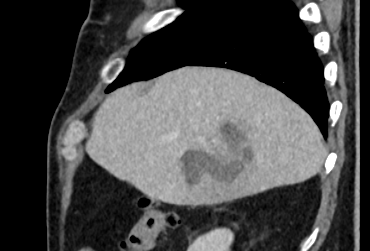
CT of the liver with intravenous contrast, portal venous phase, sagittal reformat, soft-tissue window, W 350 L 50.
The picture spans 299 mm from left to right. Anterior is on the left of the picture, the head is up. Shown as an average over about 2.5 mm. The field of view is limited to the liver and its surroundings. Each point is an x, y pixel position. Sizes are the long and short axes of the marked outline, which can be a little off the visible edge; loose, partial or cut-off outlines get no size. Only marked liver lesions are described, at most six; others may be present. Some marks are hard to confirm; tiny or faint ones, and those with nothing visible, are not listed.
Findings: Large hypoattenuating mass in the right hepatic lobe. It measures about 50 HU against about 100 HU in the liver around it. It enhances only in part, measuring from about 25 to 85 HU. Its outline is notched, as when neighboring lesions touch. Location on the image: (224, 173).
Summary: Large hypoattenuating mass in the right hepatic lobe on this plane.